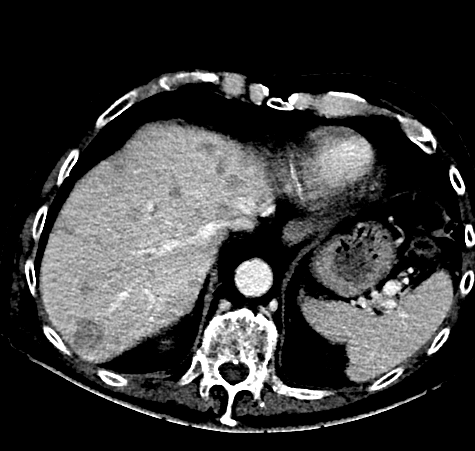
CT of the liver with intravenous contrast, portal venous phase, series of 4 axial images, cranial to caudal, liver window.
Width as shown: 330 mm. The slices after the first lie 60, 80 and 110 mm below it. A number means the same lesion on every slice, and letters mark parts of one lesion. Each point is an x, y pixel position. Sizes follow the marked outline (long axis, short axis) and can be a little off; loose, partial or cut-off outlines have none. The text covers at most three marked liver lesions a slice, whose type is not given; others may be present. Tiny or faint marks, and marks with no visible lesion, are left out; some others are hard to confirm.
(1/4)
There are at least four marked areas on this slice; they are parts of at least three liver lesions. (1) Rounded hypoattenuating focal lesion, 2.4 x 2.0 cm, in the right liver lobe, toward the back, at (88, 333). (2a) Mildly hypoattenuating part, in the left liver lobe, at (233, 182). (2b) Slightly hypoattenuating part in the left hepatic lobe, at (248, 157). Lesion 1 is hypoattenuating to the liver parenchyma by about 25 HU (75 versus 100 HU).
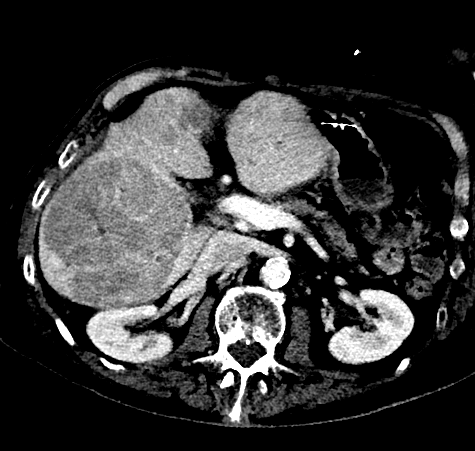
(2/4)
Two marked liver lesions are seen on this slice. (3) Hypoattenuating mass, 10.4 x 10.0 cm, mostly in the right hepatic lobe, at (118, 229). (4) Hypoattenuating lesion mainly in the left lobe, at (192, 119). Lesion 3's attenuation is about 85 HU; the adjacent liver is about 105 HU.
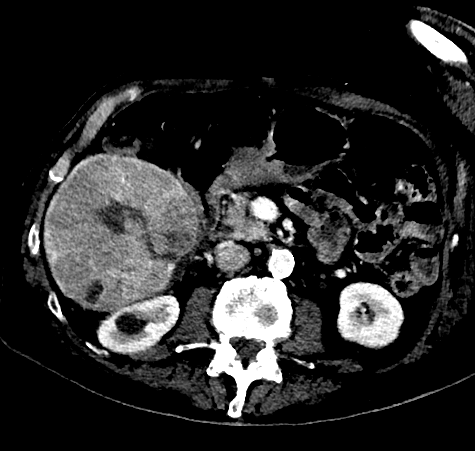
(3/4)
(3) There is a rounded mass lesion mostly in the right hepatic lobe, abutting the liver capsule, measuring about 11.0 x 10.4 cm. It shows heterogeneous contrast enhancement, from about 45 to 100 HU.
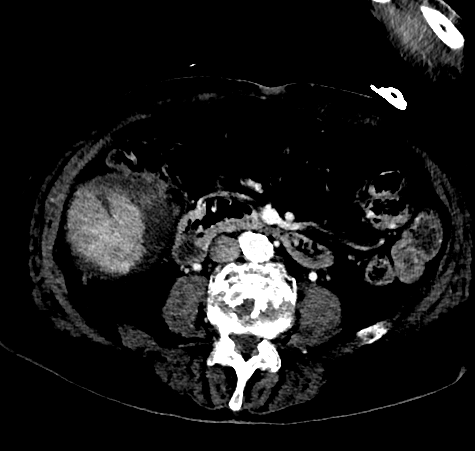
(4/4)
(3) Large lesion in the right liver lobe. It enhances only in part, measuring from about 20 to 100 HU. Position: (118, 220).
Impression: These slices show five marked liver lesions in both lobes.